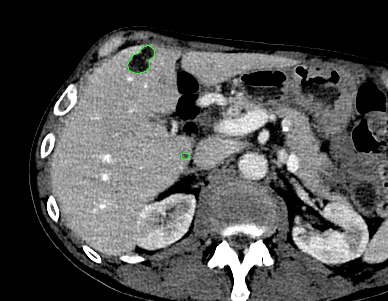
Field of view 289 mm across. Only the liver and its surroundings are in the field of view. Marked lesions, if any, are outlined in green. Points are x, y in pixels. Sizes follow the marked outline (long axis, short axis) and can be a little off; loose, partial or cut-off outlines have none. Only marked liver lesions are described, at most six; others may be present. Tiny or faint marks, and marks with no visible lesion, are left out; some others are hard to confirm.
Liver CT, portal venous phase, axial slice, liver window, W 200 L 90.
Two focal liver lesions are marked on this slice. (1) 2.3 x 1.4 cm ovoid hypoattenuating lesion in the liver, at (139, 63). (2) 0.5 cm hypoattenuating lesion in the right hepatic lobe, at (184, 156). At this size, lesion 2 is too small to characterize. Lesion 1 measures about 10 HU against about 115 HU in the liver around it. It is well circumscribed.